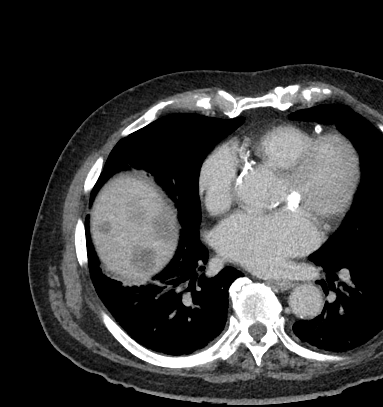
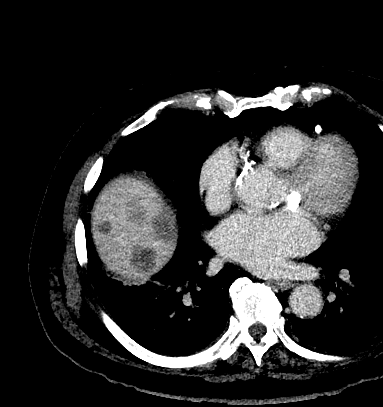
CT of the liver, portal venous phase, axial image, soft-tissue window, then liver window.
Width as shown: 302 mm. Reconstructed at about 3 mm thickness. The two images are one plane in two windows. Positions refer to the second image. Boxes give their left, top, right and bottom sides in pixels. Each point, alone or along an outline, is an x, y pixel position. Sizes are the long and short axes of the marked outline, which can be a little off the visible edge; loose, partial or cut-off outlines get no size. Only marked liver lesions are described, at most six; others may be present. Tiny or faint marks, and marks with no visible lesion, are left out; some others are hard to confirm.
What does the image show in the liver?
This slice shows four marked areas, which belong to two liver lesions. (1a) Poorly enhancing, hypoattenuating part, in the right lobe, at (164, 225). It is larger on the slices below. (2) 22 by 21 mm round hypoattenuating, poorly enhancing lesion in the right hepatic lobe, toward the back, outline (138, 246) (148, 247) (152, 249) (155, 253) (155, 264) (153, 268) (149, 271) (139, 271) (131, 264) (131, 253) (133, 249). (1b) Ovoid hypoattenuating part in the right liver lobe, at (136, 212). This slice passes near its upper end. (1c) Round hypoattenuating, poorly enhancing part, in the right liver lobe, at (104, 227). It is larger on the slices below.
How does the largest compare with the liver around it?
Part 1a measures about 55 HU against about 100 HU in the liver around it.